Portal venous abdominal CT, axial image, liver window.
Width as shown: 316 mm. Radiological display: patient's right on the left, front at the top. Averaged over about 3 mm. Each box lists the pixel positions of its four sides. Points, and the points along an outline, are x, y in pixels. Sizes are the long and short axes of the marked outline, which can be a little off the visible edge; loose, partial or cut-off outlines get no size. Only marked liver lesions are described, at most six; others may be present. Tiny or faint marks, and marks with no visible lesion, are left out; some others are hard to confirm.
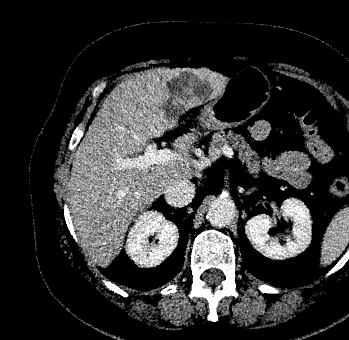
A hypoattenuating, poorly enhancing lesion is seen in the left liver lobe, abutting the liver capsule. It measures about 40 HU against about 75 HU in the liver around it. It lies at (185, 90).